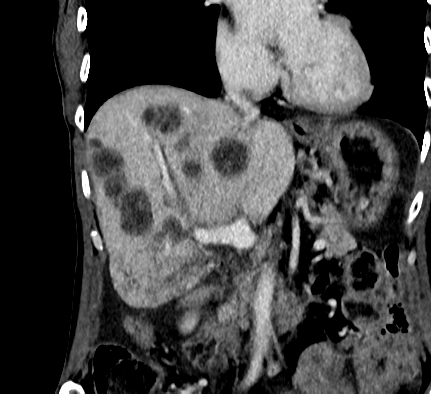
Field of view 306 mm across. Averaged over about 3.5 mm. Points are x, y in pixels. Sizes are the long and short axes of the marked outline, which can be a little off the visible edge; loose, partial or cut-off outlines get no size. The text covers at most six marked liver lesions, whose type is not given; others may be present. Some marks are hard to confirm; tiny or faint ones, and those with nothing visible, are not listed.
CT of the liver with intravenous contrast, portal venous phase, coronal reformatted image, narrow liver window (level 80, width 150 HU).
Findings: This plane shows at least three marked liver lesions. (1) Hypoattenuating, poorly enhancing mass lesion, 98 x 29 mm overall, in the right hepatic lobe, at (135, 207). (2) Large poorly enhancing, hypoattenuating lesion mainly in the right lobe, at (166, 119). (3) 30 x 28 mm round hypoattenuating, poorly enhancing lesion in the liver, at (230, 156). Lesion 1 measures about 45 HU against about 90 HU in the liver around it. It could be a cluster of lesions or two adjacent lesions that have merged.
Conclusion: Multiple liver lesions. All are hypoattenuating to the liver.